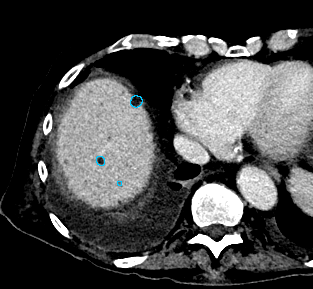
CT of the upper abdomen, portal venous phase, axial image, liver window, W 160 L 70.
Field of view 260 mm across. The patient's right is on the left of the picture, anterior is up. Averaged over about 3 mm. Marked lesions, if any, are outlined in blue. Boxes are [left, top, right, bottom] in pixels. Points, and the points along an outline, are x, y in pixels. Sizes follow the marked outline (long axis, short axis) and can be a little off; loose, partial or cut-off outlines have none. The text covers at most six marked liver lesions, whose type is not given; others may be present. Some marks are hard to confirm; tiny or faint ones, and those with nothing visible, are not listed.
Three focal liver lesions are marked on this slice. (1) Hypoattenuating lesion, 9 mm, in the liver, at (136, 101). (2) Hypoattenuating lesion, 7 mm, in the right lobe, at (100, 160). (3) Hypoattenuating focal lesion, 3 mm, in the right hepatic lobe, at (119, 183). All are too small to characterize.